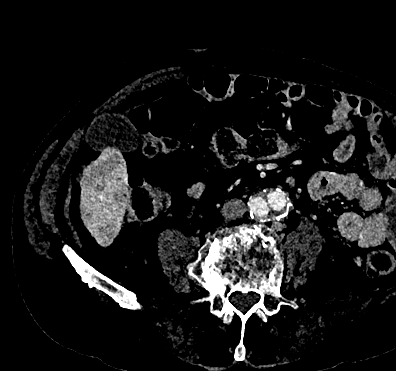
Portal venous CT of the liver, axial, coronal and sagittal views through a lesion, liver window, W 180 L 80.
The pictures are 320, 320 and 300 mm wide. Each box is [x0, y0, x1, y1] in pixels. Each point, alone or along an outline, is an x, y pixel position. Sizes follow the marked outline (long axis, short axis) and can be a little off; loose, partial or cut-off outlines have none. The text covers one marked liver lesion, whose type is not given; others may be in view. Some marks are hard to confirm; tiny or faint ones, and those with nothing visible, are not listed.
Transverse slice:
This slice shows a hypoattenuating lesion in the right hepatic lobe, subcapsular. Its attenuation is about 80 HU; the adjacent liver is about 100 HU. It lies at (106, 234).
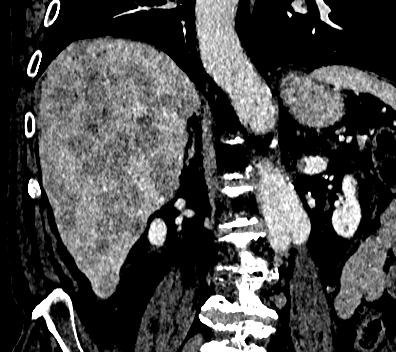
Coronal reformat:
19 x 15 mm. Its outline runs through 107,273 112,273 116,277 116,283 113,291 108,295 105,295 104,293 101,293 97,290 97,286 99,279 106,275.
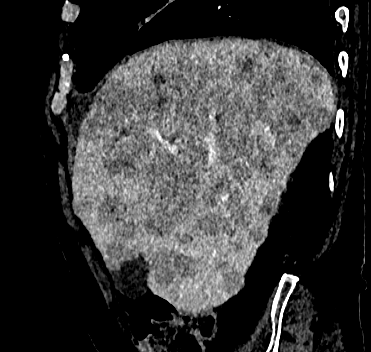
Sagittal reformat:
17 x 13 mm. Outline: 230,273 235,273 240,278 240,286 238,290 234,293 230,293 227,290 225,282 225,278.
Conclusion: Hypoattenuating lesion in the right hepatic lobe.